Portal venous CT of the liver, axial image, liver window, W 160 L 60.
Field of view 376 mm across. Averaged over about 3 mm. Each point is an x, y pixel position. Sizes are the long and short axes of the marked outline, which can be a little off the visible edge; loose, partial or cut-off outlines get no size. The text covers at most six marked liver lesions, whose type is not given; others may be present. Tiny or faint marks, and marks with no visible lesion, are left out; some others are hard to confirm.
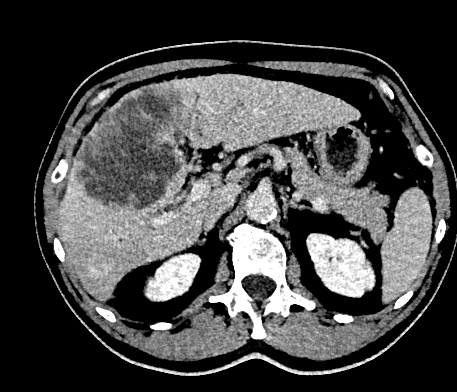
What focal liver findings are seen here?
A hypoattenuating, poorly enhancing mass is seen mostly in the right hepatic lobe; it measures about 112 by 77 mm on this slice.
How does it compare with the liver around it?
It is hypoattenuating to the liver parenchyma by about 45 HU (35 versus 80 HU).